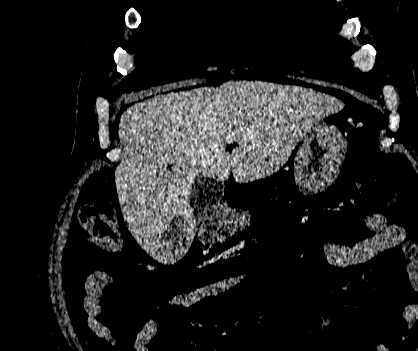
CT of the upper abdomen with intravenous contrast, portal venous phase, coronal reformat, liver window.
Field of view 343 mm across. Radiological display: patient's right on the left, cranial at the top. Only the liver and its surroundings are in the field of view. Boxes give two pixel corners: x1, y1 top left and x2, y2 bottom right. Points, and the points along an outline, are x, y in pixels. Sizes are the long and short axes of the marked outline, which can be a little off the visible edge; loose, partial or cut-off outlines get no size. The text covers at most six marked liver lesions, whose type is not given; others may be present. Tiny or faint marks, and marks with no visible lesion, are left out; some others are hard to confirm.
{"findings": "Two marked liver lesions are seen on this plane. (1) Round hypoattenuating, poorly enhancing lesion, 26 by 22 mm, in the liver, outline 173,217 181,217 185,224 187,240 185,245 183,246 167,242 161,237 165,224 170,221. (2) 5 mm hypoattenuating lesion in the liver, outline 169,165 172,165 172,170 169,170 168,168. At this size, lesion 2 is too small to characterize.", "appearance": "Lesion 1's attenuation is about 45 HU; the adjacent liver is about 85 HU.", "impression": "Two liver lesions, the largest 2.6 cm on this plane."}